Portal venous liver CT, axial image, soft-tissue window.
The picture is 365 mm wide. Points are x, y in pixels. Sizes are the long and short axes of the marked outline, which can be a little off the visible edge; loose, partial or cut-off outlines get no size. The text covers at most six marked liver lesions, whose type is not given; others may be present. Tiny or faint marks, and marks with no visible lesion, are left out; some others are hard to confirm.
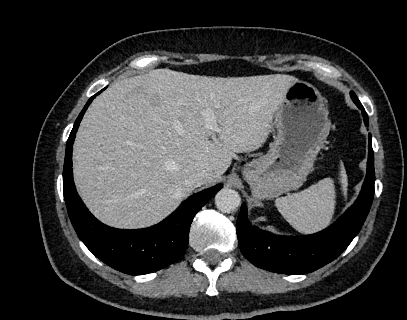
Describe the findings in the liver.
There is a hypoattenuating lesion in the liver, measuring about 1.1 x 1.0 cm.
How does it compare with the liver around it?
It measures about 75 HU against about 95 HU in the liver around it.
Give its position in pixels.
Location on the image: (155, 100).